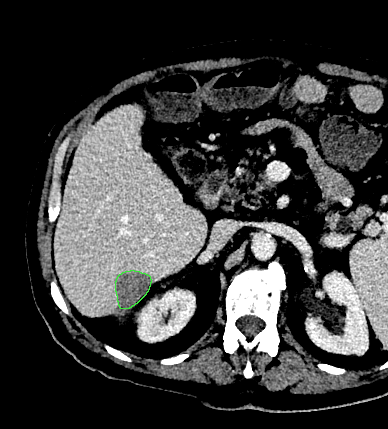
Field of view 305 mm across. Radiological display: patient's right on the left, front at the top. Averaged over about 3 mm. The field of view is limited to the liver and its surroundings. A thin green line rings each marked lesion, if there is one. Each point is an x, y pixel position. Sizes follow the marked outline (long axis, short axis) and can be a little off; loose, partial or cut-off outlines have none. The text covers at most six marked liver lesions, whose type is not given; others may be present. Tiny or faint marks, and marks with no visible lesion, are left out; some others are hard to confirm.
CT abdomen, portal venous phase, transverse slice, liver window.
FINDINGS: There is an oval poorly enhancing, hypoattenuating mass in the right liver lobe, posteriorly, subcapsular, measuring about 33 by 25 mm. It is hypoattenuating to the liver parenchyma by about 35 HU (40 versus 75 HU).
Impression: Oval poorly enhancing, hypoattenuating mass in the right liver lobe, up to 3.3 cm here.